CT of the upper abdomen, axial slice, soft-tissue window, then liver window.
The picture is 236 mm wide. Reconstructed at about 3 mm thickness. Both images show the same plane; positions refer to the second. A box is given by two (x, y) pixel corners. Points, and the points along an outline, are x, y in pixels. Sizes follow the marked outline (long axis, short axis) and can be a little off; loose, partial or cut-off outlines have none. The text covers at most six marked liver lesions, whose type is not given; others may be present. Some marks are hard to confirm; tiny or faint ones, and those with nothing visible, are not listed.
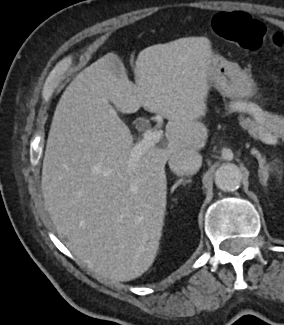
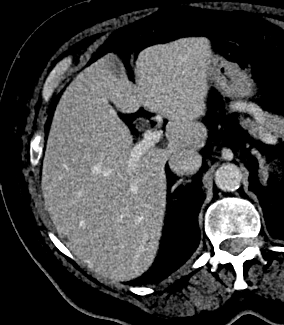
Three focal liver lesions are marked on this slice. (1) 19 x 11 mm ovoid hypoattenuating lesion in the right liver lobe, anteriorly, subcapsular, within (107, 56)-(122, 76). (2) 10 x 8 mm ovoid hypoattenuating lesion in the liver, within (155, 140)-(166, 148). (3) Hypoattenuating lesion, 6 mm, in the right lobe, posteriorly, within (63, 236)-(68, 241). At this size, lesion 3 is too small to characterize. Lesion 1 is hypoattenuating to the liver parenchyma by about 35 HU (45 versus 80 HU).